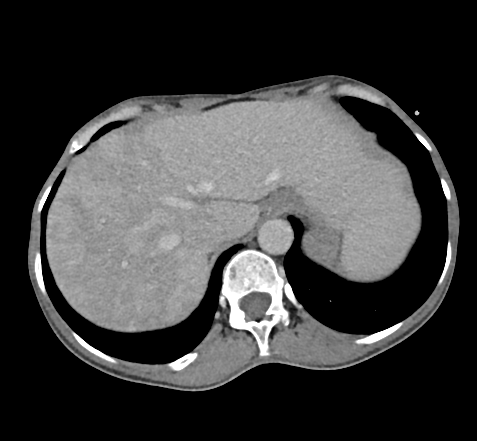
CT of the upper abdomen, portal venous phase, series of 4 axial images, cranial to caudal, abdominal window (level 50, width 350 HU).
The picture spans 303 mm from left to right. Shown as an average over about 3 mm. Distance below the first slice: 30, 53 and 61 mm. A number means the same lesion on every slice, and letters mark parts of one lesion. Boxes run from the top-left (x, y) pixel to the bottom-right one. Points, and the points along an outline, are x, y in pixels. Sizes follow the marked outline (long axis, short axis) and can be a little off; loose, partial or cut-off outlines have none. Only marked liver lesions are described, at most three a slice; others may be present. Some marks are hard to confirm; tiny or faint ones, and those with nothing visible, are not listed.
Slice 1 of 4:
No focal liver lesion is marked on this slice.
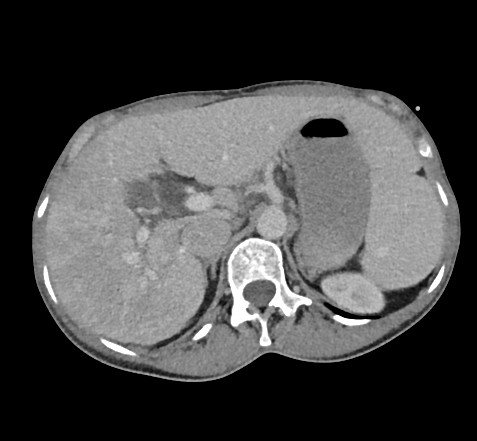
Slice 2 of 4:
No focal liver lesion is marked on this slice.
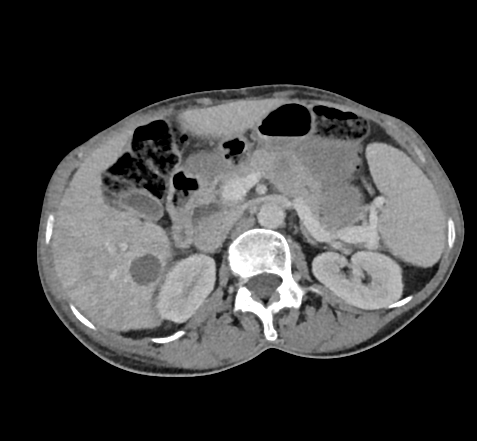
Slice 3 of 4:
(1) Hypoattenuating lesion in the right liver lobe, about 21 by 19 mm. It is hypoattenuating to the liver parenchyma by about 70 HU (25 versus 95 HU). It is well circumscribed. Location on the image: (130, 255) to (160, 284).
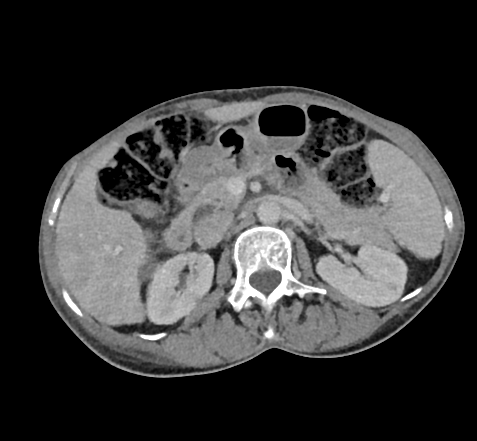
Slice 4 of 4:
(1) There is a hypoattenuating lesion in the right lobe. It is larger on the slices above. Position: (144, 270).
Impression: The scan holds one marked liver lesion in the right lobe.